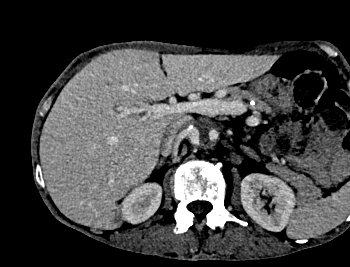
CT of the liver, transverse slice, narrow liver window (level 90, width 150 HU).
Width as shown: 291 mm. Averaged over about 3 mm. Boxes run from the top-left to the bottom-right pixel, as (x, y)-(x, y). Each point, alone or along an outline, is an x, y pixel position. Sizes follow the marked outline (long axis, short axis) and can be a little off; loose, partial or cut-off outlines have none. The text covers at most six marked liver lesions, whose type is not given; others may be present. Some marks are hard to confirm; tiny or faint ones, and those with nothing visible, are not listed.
{"findings": "A hypoattenuating lesion is seen in the right lobe, toward the back. It is larger on the slices above.", "position": "It lies at (117, 218).", "impression": "Hypoattenuating lesion in the right lobe on this slice."}